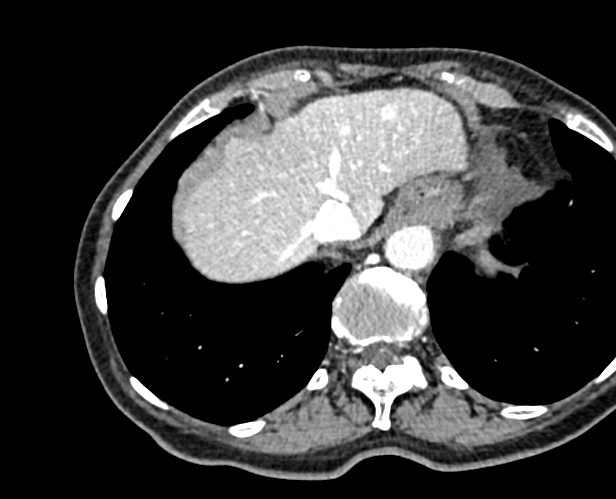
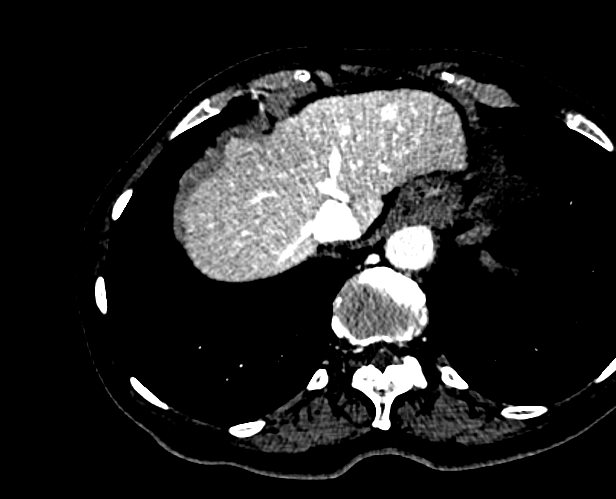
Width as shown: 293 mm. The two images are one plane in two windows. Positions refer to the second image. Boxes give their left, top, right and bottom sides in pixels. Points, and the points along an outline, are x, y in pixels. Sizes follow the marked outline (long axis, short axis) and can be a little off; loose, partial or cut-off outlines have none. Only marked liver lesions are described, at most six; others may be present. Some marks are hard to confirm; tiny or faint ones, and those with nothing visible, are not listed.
Liver CT, transverse slice, shown in an abdominal window and a narrow liver window.
On this image: Markedly hyperattenuating lesion in the left lobe, about 6 mm. It is too small to characterize. Its bounding box is left=382, top=108, right=394, bottom=118.
IMPRESSION: Markedly hyperattenuating lesion, 6 mm, in the left lobe.